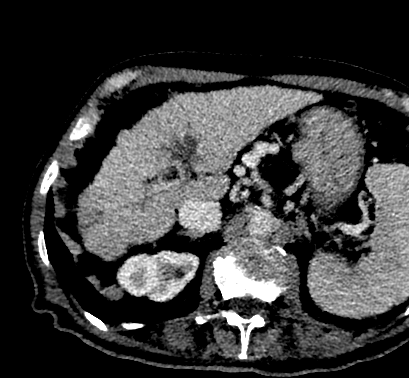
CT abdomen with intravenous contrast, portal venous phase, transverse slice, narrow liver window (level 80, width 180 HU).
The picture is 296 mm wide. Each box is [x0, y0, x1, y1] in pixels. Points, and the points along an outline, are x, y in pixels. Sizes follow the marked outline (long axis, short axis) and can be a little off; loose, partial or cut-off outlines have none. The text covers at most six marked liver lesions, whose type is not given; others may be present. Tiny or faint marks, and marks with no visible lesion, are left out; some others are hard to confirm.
Description: This slice shows two marked liver lesions. (1) Hypoattenuating, poorly enhancing lesion, in the liver, at (183, 151). (2) Hypoattenuating focal lesion, 4 mm, in the right hepatic lobe, within [97, 211, 101, 216]. Lesion 2 is too small to characterize. Lesion 1 measures about 45 HU against about 90 HU in the liver around it.
Conclusion: Two liver lesions on this slice.